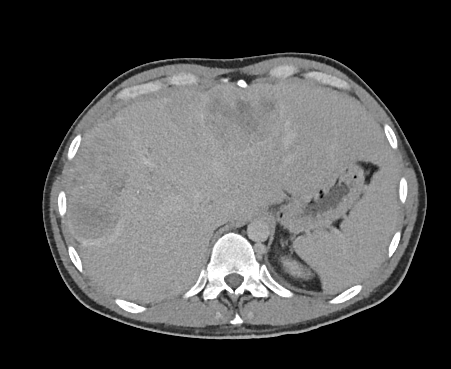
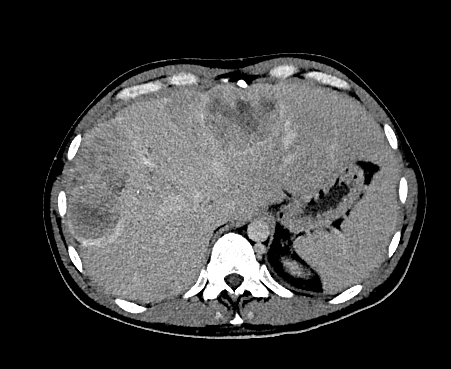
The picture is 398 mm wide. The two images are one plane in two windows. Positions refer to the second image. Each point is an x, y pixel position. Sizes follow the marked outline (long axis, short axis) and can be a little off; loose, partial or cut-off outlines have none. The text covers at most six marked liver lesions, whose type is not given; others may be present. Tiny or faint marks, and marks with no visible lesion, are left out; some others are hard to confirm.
CT of the liver, axial slice, soft-tissue window, then liver window.
- Findings: At least two marked liver lesions are seen on this slice. (1) Slightly hypoattenuating mass lesion, 97 x 56 mm, in the right lobe, at (104, 193). (2) Rounded faintly hypoattenuating mass, 66 x 56 mm, in the left hepatic lobe, at (236, 118).
- Appearance: Lesion 1 is hypoattenuating to the liver parenchyma by about 10 HU (70 versus 80 HU).
- Impression: Multiple liver lesions in both lobes, up to 9.7 cm here.